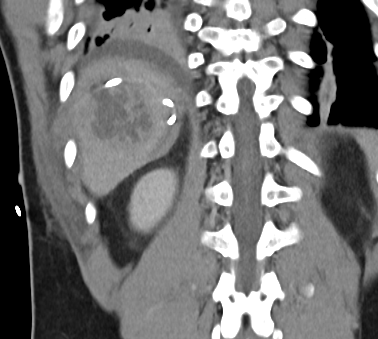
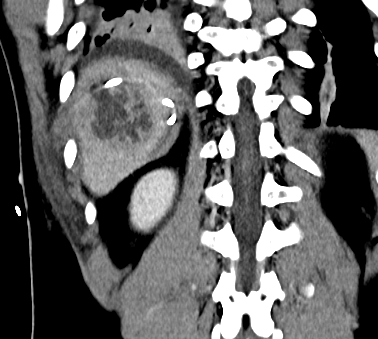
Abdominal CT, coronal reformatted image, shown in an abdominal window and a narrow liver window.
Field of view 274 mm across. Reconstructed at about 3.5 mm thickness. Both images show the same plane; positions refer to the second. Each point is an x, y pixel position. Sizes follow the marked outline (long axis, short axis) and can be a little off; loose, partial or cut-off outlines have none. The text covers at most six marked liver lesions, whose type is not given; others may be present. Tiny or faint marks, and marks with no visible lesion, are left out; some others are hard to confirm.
Description: Two focal liver lesions are marked on this plane. (1) 52 by 45 mm round hypoattenuating mass lesion in the right liver lobe, at (121, 116). (2) Hypoattenuating lesion in the right hepatic lobe, subcapsular, at (166, 137). Lesion 1's attenuation is about 35 HU; the adjacent liver is about 80 HU.
IMPRESSION: Two liver lesions in the right lobe on this plane.